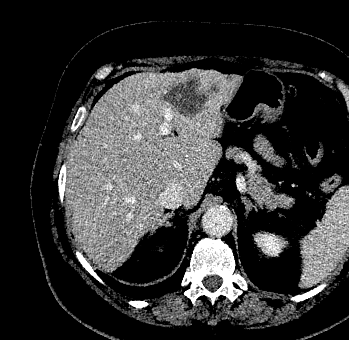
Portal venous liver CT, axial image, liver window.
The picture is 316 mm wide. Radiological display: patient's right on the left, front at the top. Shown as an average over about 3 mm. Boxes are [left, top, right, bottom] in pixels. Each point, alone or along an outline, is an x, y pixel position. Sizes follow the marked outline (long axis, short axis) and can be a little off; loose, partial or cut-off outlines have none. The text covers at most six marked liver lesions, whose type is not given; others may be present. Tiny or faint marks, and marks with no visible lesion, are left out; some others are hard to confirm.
There is a hypoattenuating lesion in the left liver lobe, measuring about 5.1 x 3.8 cm overall. Its attenuation is about 30 HU; the adjacent liver is about 80 HU. It may consist of adjoining lesions. Position: [163, 74, 218, 115].